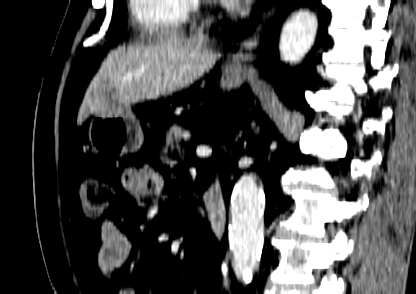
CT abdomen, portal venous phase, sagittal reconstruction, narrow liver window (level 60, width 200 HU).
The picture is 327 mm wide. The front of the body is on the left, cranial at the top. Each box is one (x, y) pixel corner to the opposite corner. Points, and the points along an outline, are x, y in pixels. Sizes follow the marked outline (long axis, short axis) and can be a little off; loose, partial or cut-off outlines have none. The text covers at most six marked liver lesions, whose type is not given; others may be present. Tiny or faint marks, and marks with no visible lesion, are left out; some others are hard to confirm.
There is a poorly enhancing, hypoattenuating lesion in the left hepatic lobe. Its attenuation is about 50 HU; the adjacent liver is about 80 HU. Location on the image: (113, 103).